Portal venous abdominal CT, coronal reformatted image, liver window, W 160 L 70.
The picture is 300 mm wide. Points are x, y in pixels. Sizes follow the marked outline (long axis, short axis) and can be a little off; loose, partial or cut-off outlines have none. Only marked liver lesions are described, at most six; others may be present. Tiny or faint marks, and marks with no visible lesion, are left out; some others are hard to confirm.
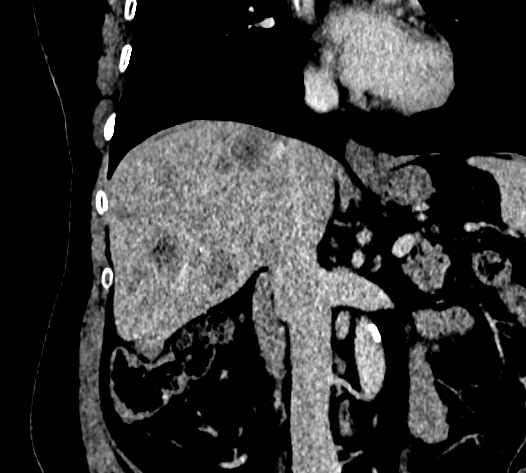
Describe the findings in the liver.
This plane shows at least five marked liver lesions. (1) Hypoattenuating mass lesion mostly in the right hepatic lobe, subcapsular, at (248, 148). (2) Hypoattenuating lesion, 24 by 20 mm, in the right lobe, at (164, 252). (3) 21 by 17 mm hypoattenuating focal lesion in the right lobe, at (222, 269). (4) Hypoattenuating lesion, in the right hepatic lobe, at (139, 275). (5) Hypoattenuating focal lesion in the right lobe, at (167, 171). This plane passes near its edge.
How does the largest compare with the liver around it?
Lesion 1's attenuation is about 60 HU; the adjacent liver is about 80 HU.